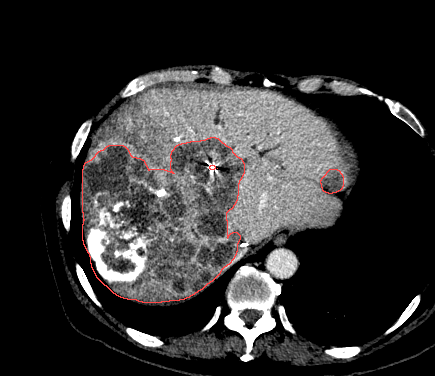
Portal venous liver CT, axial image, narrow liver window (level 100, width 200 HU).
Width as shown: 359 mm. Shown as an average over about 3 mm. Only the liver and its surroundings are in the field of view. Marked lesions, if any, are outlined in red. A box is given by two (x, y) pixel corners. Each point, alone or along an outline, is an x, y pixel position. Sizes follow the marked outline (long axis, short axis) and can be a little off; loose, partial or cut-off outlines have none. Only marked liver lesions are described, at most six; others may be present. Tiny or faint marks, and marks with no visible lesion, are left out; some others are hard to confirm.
FINDINGS: Two focal liver lesions are marked on this slice. (1) Heterogeneous lesion, 153 x 140 mm, in the liver, abutting the liver capsule, at (154, 236). (2) Rounded hypoattenuating lesion, 20 x 17 mm, in the left hepatic lobe, at (333, 181). A markedly hyperattenuating focus of over 500 HU lies within lesion 1 at (95, 248).
Impression: Two liver lesions in both lobes, the largest 15.3 cm on this slice.